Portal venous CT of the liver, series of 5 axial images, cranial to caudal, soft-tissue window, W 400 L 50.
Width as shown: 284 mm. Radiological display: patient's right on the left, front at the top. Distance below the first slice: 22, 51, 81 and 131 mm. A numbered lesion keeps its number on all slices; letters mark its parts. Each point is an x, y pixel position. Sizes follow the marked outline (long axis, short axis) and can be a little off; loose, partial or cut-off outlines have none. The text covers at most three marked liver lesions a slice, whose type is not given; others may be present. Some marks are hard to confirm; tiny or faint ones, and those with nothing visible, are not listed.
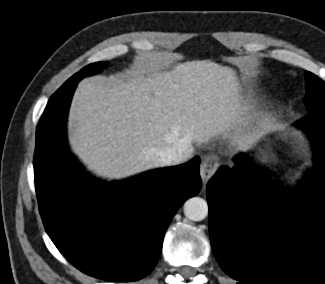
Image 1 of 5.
(1) Hypoattenuating lesion in the left lobe, about 7 mm. It is too small to characterize. Location on the image: (152, 94).
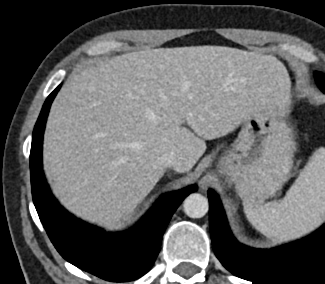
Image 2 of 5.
(2) This slice shows a hypoattenuating lesion in the right liver lobe, about 4 mm. At this size it is too small to characterize. It lies at (53, 180).
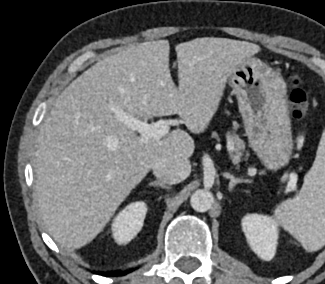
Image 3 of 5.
No liver lesion is outlined on this slice.
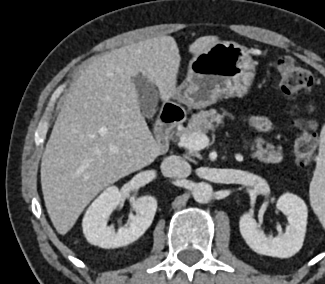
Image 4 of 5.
No liver lesion is outlined on this slice.
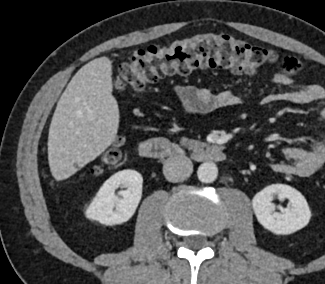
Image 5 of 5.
(3) Hypoattenuating lesion in the right liver lobe, subcapsular, about 6 mm. At this size it is too small to characterize. Position: (75, 165).
Conclusion: These slices show three marked liver lesions in both lobes.